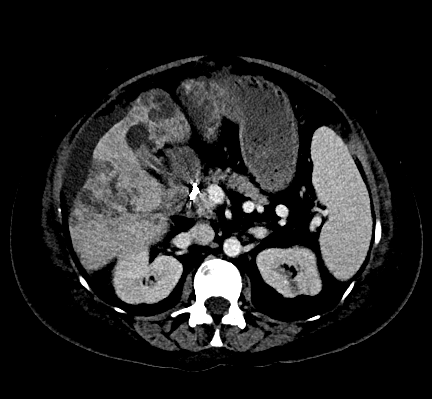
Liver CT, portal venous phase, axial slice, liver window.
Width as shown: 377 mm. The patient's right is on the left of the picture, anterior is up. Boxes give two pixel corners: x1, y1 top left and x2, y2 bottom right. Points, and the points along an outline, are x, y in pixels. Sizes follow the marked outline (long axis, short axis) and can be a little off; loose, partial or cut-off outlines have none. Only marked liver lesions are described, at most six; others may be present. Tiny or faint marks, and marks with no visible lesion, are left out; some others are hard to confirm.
On this image: One marked liver lesion appears as at least three separate parts on this slice. (1a) Large lobulated hypoattenuating part in the right lobe, at (105, 194). (1b) Lobulated hypoattenuating part, in the liver, at (162, 112). (1c) Lobulated hypoattenuating part, in the left liver lobe, at (202, 108). Part 1a is hypoattenuating to the liver parenchyma by about 20 HU (55 versus 75 HU). Its outline is notched, as when neighboring lesions touch.